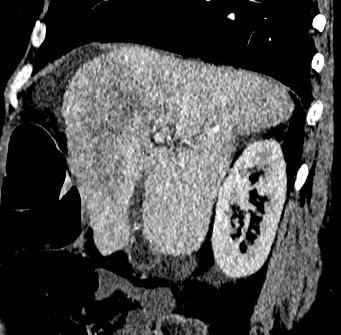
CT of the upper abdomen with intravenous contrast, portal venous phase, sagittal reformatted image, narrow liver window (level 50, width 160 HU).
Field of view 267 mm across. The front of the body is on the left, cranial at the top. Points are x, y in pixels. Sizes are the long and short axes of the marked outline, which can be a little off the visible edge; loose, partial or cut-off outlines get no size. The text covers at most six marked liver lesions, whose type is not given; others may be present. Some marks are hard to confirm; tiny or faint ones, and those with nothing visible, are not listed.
- Findings: Large mildly hypoattenuating lesion in the liver.
- Appearance: It measures about 55 HU against about 70 HU in the liver around it. It could be a cluster of lesions or two adjacent lesions that have merged.
- Position: (113, 100).
- Impression: Large mildly hypoattenuating lesion in the liver on this plane.